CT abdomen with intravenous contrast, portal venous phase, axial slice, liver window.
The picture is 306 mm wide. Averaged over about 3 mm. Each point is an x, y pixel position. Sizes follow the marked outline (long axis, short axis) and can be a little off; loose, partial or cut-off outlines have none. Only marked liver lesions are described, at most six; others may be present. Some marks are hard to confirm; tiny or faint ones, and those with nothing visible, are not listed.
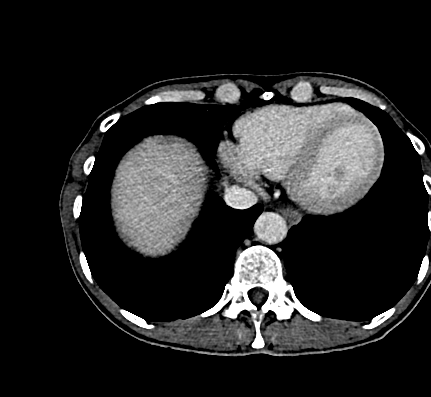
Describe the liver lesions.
A hypoattenuating lesion is seen in the liver. It is larger on the slices below.
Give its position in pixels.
Position: (167, 141).